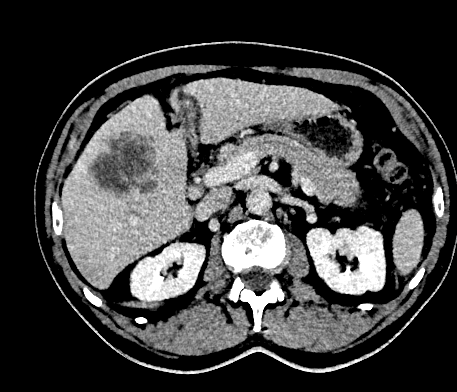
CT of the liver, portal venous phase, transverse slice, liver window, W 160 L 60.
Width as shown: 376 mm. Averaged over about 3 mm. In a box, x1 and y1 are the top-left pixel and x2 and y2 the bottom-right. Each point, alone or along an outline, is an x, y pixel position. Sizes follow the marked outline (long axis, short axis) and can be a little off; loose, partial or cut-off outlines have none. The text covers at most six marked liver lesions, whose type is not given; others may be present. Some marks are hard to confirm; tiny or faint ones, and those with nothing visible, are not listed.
Findings: A hypoattenuating, poorly enhancing lesion is seen in the right lobe. It is larger on the slices above. It measures about 40 HU against about 90 HU in the liver around it. Location on the image: (130, 158).
IMPRESSION: Hypoattenuating, poorly enhancing lesion in the right lobe.